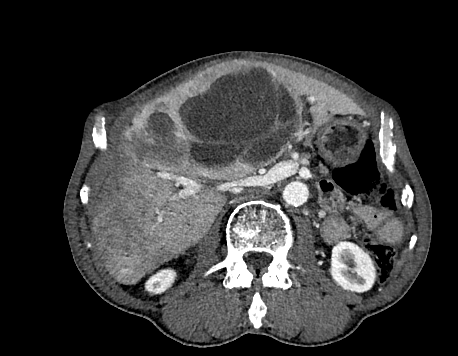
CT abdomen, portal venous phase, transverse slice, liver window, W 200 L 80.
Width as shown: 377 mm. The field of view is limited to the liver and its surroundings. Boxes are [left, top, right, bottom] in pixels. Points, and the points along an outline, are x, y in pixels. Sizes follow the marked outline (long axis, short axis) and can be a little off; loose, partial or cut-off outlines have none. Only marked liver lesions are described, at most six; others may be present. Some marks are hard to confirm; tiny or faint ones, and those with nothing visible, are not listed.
{"findings": "Hypoattenuating, poorly enhancing lesion in the liver, about 140 x 78 mm.", "appearance": "It is hypoattenuating to the liver parenchyma by about 55 HU (35 versus 90 HU).", "position": "[130, 68, 298, 167].", "impression": "Hypoattenuating, poorly enhancing lesion, 14.0 cm, in the liver."}